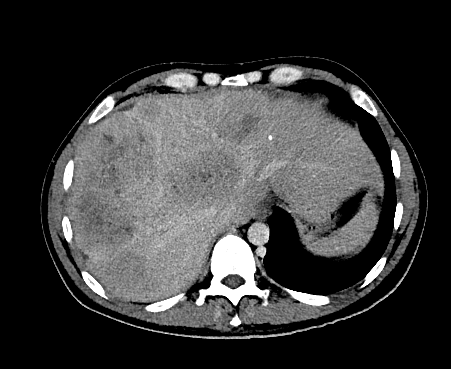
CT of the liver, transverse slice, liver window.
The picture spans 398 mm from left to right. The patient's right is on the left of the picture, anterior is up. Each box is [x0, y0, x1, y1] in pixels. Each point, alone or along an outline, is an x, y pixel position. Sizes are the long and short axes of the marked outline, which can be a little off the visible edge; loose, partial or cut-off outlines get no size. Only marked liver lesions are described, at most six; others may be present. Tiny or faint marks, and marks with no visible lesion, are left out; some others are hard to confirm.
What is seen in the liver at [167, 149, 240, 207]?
Ovoid faintly hypoattenuating lesion in the liver, about 6.7 x 4.8 cm. It measures about 70 HU against about 85 HU in the liver around it.
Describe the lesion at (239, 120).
Mildly hypoattenuating mass lesion in the left lobe. It measures about 70 HU against about 80 HU in the liver around it.
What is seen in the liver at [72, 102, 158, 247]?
Heterogeneous lesion mostly in the right hepatic lobe, about 14.1 x 7.2 cm.